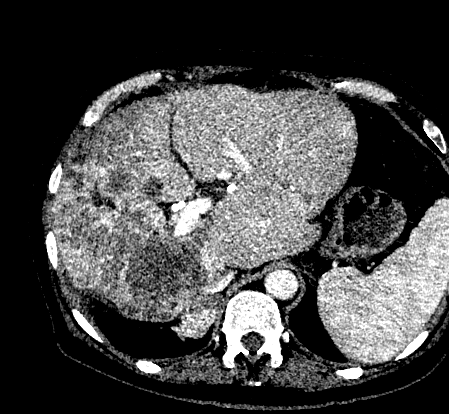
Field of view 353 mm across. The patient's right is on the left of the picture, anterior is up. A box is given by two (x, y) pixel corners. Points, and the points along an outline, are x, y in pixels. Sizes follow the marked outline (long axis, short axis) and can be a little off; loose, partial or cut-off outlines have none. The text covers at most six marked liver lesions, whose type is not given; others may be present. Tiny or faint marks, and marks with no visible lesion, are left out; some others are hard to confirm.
Liver CT with intravenous contrast, portal venous phase, axial slice, narrow liver window (level 80, width 150 HU).
Description: There are four marked areas on this slice; they are parts of two liver lesions. (1a) Large hypoattenuating part, mainly in the right lobe, at (113, 247). (1b) Round hypoattenuating, poorly enhancing part, 18 x 16 mm, in the liver, within (142, 177)-(162, 198). (1c) Hypoattenuating, poorly enhancing part, 19 x 12 mm, in the right lobe, within (67, 171)-(84, 191). (2) Hypoattenuating lesion, in the left lobe, at (306, 197). This slice passes near its upper end. Part 1a is hypoattenuating to the liver parenchyma by about 20 HU (75 versus 95 HU). It is partially enhancing, ranging from about 35 to 115 HU. It may consist of adjoining lesions.
Impression: Multiple liver lesions in both lobes. All are hypoattenuating to the liver.